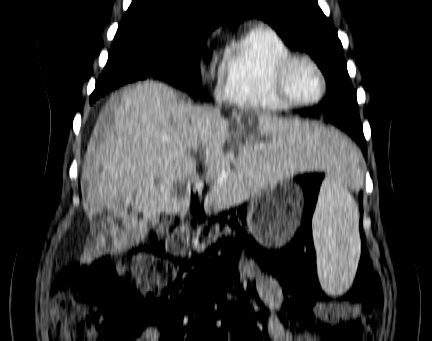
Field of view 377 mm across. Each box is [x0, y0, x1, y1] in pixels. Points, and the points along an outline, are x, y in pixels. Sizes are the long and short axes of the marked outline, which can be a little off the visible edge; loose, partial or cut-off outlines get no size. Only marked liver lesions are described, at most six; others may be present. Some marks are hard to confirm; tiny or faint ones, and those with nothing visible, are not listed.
Portal venous CT of the liver, coronal reformatted image, liver window, W 160 L 70.
On this image: This plane shows at least eight marked areas, which belong to at least three liver lesions. (1a) Lobulated hypoattenuating part in the right liver lobe, 62 by 35 mm overall, outline 121,198 133,212 141,212 142,219 130,217 124,231 115,238 110,251 96,254 95,257 86,257 84,243 89,215 98,212 103,206 116,203. (1b) Poorly enhancing, hypoattenuating part, 50 by 46 mm overall, in the left hepatic lobe, outline 221,106 230,106 231,109 254,109 257,115 261,134 267,135 267,139 265,140 265,142 252,142 251,145 242,145 236,156 234,156 233,154 224,154 223,143 227,136 228,120 224,119 224,117 221,116 220,114. (1c) Lobulated poorly enhancing, hypoattenuating part, in the left lobe, at (198, 155). (1d) Round poorly enhancing, hypoattenuating part, 17 by 15 mm, in the liver, outline 174,183 187,183 187,197 185,199 177,199 175,197 175,195 173,194. (1e) Slightly hypoattenuating part in the right hepatic lobe, at (105, 122). (2) Hypoattenuating lesion, in the left liver lobe, subcapsular, at (211, 209). Part 1a is hypoattenuating to the liver parenchyma by about 25 HU (55 versus 80 HU). It could be a cluster of lesions or two adjacent lesions that have merged.
IMPRESSION: Multiple liver lesions in both lobes, up to 6.2 cm here. All are hypoattenuating to the liver.